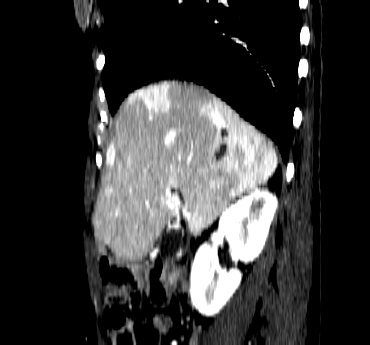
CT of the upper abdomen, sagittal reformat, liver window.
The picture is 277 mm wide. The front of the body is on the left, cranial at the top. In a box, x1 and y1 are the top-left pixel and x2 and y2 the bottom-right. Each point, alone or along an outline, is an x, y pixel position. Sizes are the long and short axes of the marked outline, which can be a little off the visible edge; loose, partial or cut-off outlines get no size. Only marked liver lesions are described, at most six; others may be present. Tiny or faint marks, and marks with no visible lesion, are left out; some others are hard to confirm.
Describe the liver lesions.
There are three marked areas on this plane; they are parts of two liver lesions. (1a) Lobulated part mainly in the right lobe, at (231, 179). (1b) 14 by 9 mm ovoid hypoattenuating part in the right lobe, within x1=213 y1=144 x2=226 y2=159. (2) Hypoattenuating lesion, 7 mm, in the right liver lobe, within x1=220 y1=128 x2=227 y2=135. Lesion 2 is too small to characterize.
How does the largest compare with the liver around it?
Part 1a could be a cluster of lesions or two adjacent lesions that have merged.